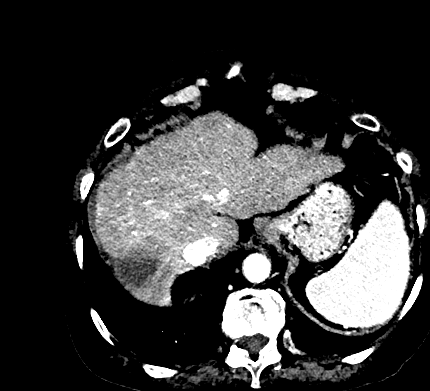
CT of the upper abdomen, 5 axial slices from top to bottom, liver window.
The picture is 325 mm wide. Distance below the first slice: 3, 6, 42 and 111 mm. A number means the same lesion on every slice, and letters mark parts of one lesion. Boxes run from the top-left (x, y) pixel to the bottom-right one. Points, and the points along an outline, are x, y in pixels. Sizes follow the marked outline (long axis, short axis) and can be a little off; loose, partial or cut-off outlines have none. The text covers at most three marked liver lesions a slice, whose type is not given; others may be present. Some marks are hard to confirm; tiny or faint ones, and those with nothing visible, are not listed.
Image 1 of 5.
(1) Hypoattenuating lesion in the right liver lobe. It measures about 25 HU against about 65 HU in the liver around it. Location on the image: (135, 270).
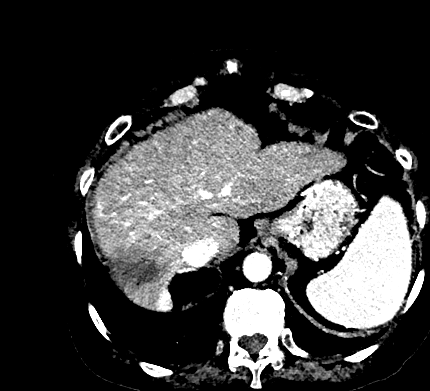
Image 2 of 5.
Three marked liver lesions are seen on this slice. (1) Hypoattenuating lesion in the right liver lobe, at (136, 270). (2) Hyperattenuating lesion, 15 x 13 mm, in the right lobe, within (155, 292) to (171, 310). (3) 5 mm hypoattenuating lesion in the left lobe, within (236, 126) to (241, 130). Lesion 3 is too small to characterize. Lesion 1 measures about 30 HU against about 65 HU in the liver around it.
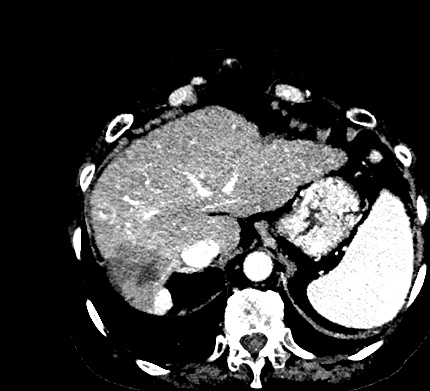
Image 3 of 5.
This slice shows at least two marked liver lesions. (1) 19 x 16 mm round hypoattenuating lesion in the right hepatic lobe, within (134, 263) to (157, 282). (2) 19 x 14 mm hyperattenuating lesion in the right hepatic lobe, within (153, 290) to (170, 311). Lesion 1 is hypoattenuating to the liver parenchyma by about 40 HU (30 versus 70 HU).
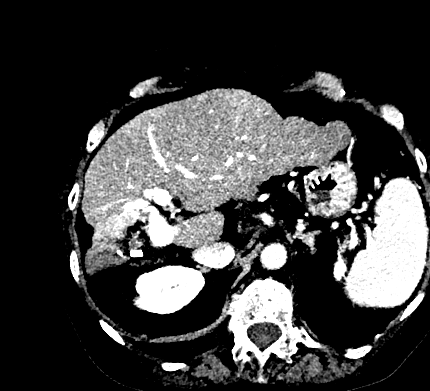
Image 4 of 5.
No marked lesion here.
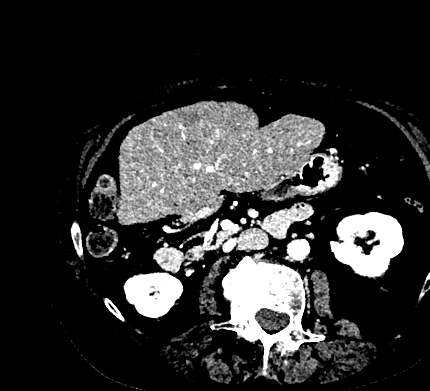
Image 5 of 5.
(4) There is a hypoattenuating lesion in the liver, measuring about 13 x 10 mm. It is hypoattenuating to the liver parenchyma by about 20 HU (55 versus 75 HU). It lies within (182, 111) to (198, 124).
IMPRESSION: Four liver lesions are marked in the scan in both lobes.